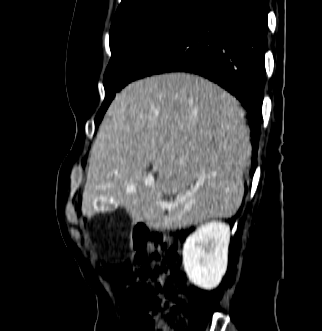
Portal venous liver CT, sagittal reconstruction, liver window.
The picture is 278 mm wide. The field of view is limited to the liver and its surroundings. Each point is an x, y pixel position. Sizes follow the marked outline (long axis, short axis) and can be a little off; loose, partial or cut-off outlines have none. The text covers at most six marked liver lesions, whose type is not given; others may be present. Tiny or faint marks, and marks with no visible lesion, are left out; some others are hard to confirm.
There is a nearly isoattenuating lesion in the right liver lobe, anteriorly. Its attenuation is about 125 HU; the adjacent liver is about 120 HU. Position: (103, 204).